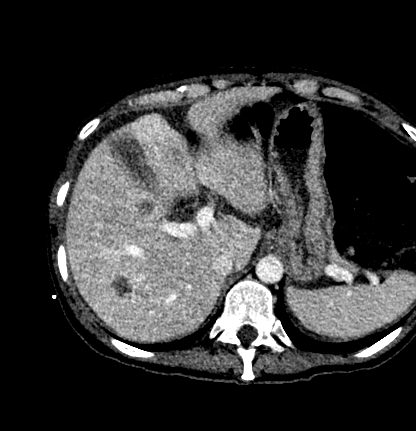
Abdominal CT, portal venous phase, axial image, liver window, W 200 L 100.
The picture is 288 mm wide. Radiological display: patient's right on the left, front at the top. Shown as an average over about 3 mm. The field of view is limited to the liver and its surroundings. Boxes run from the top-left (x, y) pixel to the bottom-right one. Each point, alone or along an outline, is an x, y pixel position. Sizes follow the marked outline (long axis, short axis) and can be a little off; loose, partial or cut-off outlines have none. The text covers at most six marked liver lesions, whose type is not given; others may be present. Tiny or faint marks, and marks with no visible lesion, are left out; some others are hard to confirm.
Two focal liver lesions are marked on this slice. (1) Hypoattenuating lesion, 14 by 12 mm, in the right lobe, toward the back, outline 118,277 125,278 130,285 130,291 123,296 118,295 112,286 114,280. (2) 11 by 9 mm round hypoattenuating lesion in the right lobe, outline 143,202 149,202 152,204 152,209 148,214 141,214 139,211 139,206. Lesion 1's attenuation is about 60 HU; the adjacent liver is about 130 HU. Its margin is well defined.